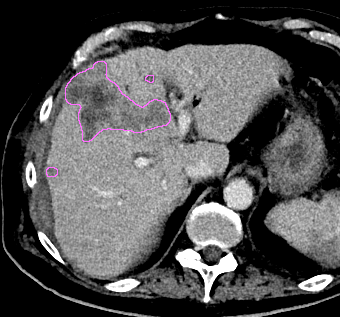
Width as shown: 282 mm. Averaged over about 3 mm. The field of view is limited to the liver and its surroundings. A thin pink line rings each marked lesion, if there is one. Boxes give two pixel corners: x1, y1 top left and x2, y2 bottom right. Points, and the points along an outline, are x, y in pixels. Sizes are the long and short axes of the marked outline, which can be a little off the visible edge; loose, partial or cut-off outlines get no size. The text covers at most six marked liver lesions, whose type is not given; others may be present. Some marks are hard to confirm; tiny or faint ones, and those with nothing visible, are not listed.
Portal venous CT of the liver, axial image, liver window.
- Findings: Three focal liver lesions are marked on this slice. (1) Hypoattenuating lesion mostly in the right hepatic lobe, 9.0 x 6.6 cm overall, at (103, 106). (2) 0.8 cm hypoattenuating focal lesion in the right hepatic lobe, at (51, 171). (3) Hypoattenuating lesion, 0.6 cm, in the liver, at (150, 78). Lesion 3 is too small to characterize.
- Appearance: Lesion 1 measures about 60 HU against about 90 HU in the liver around it. It could be a cluster of lesions or two adjacent lesions that have merged.
- Impression: Three liver lesions, the largest 9.0 cm on this slice. All are hypoattenuating to the liver.